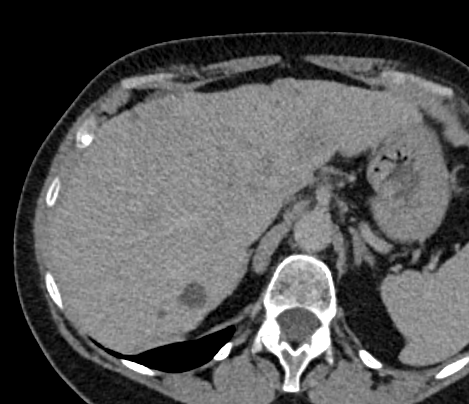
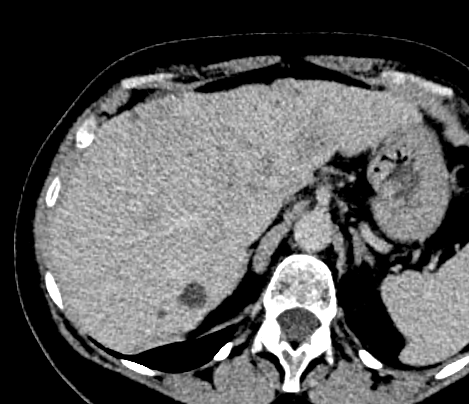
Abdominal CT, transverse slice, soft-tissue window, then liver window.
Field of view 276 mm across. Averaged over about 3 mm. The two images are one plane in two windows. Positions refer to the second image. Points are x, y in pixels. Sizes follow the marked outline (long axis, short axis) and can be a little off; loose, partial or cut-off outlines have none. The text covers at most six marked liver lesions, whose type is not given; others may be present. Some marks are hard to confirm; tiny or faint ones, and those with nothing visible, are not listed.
{"findings": "This slice shows at least four marked liver lesions. (1) Slightly hypoattenuating focal lesion, in the left hepatic lobe, at (312, 137). It is larger on the slices below. (2) 17 x 15 mm hypoattenuating lesion in the right lobe, toward the back, at (194, 295). (3) Hypoattenuating focal lesion in the liver, at (267, 166). (4) 5 mm hypoattenuating focal lesion in the right lobe, posteriorly, at (161, 313). At this size, lesion 4 is too small to characterize.", "appearance": "Lesion 1 is hypoattenuating to the liver parenchyma by about 15 HU (65 versus 80 HU).", "impression": "Multiple liver lesions in both lobes. All are hypoattenuating to the liver."}